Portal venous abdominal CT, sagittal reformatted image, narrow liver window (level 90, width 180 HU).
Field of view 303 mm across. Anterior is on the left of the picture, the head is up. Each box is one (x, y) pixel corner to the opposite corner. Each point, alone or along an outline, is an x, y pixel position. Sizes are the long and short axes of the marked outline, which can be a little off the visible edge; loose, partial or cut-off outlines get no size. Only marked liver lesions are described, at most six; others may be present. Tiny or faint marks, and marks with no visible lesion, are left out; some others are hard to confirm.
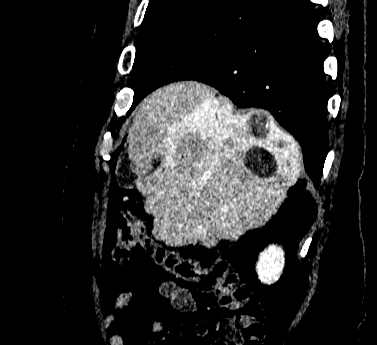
Findings: At least four marked liver lesions are seen on this plane. (1) Oval hypoattenuating mass, 32 by 22 mm, in the right lobe, outline 188,132 197,133 205,142 206,150 199,161 185,168 179,168 177,166 176,161 176,148 179,145 182,137 185,133. (2) 30 by 23 mm oval hypoattenuating lesion in the right hepatic lobe, toward the back, outline 253,146 262,147 272,154 276,163 274,175 268,177 261,177 255,175 246,166 245,163 246,153 248,149. (3) Hypoattenuating focal lesion, 22 by 20 mm, in the right liver lobe, toward the back, outline 255,112 262,112 267,116 268,131 267,134 263,137 249,135 247,134 246,131 246,122 249,116. (4) 10 by 8 mm rounded hypoattenuating lesion in the right liver lobe, outline 227,138 234,138 235,144 230,147 226,146 225,141. Lesion 1 is hypoattenuating to the liver parenchyma by about 25 HU (100 versus 125 HU).
IMPRESSION: Multiple liver lesions in the right lobe, up to 3.2 cm here. All are hypoattenuating to the liver.